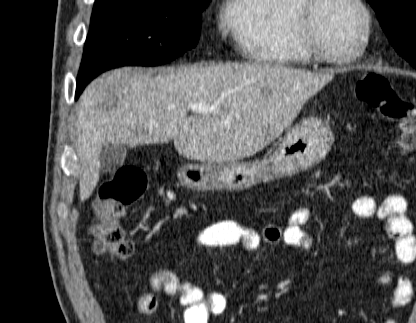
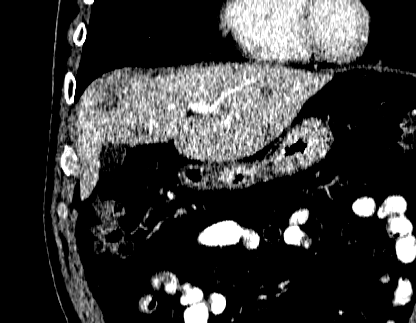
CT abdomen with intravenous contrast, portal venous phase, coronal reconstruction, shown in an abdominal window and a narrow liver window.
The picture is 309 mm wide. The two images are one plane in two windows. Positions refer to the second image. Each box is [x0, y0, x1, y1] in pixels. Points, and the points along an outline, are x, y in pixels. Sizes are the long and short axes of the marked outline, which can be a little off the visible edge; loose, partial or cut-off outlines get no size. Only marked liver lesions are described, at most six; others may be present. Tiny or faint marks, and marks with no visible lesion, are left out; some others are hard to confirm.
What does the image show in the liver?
Four marked liver lesions are seen on this plane. (1) Hypoattenuating focal lesion in the right liver lobe, at (107, 94). This plane passes near its edge. (2) Hypoattenuating focal lesion, in the liver, at (139, 128). (3) Hypoattenuating focal lesion, 0.9 cm, in the left liver lobe, within [261, 87, 271, 96]. (4) Hypoattenuating lesion in the left hepatic lobe, at (268, 133). At this size, lesion 3 is too small to characterize.
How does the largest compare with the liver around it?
Lesion 1 measures about 60 HU against about 85 HU in the liver around it.